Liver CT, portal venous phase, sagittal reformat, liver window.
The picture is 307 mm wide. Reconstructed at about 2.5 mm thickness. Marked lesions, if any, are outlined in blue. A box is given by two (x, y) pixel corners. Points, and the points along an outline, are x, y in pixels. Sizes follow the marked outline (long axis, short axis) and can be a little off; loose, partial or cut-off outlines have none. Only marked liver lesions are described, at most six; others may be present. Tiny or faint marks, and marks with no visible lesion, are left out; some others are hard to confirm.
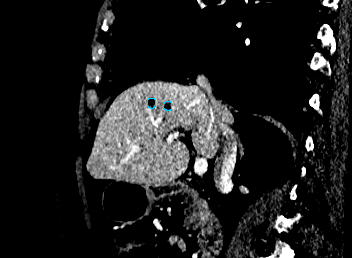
Description: Two marked liver lesions are seen on this plane. (1) Hypoattenuating focal lesion, 8 mm, in the liver, at (151, 102). (2) 7 mm hypoattenuating lesion in the liver, at (167, 105). At this size, both are too small to characterize.
Summary: Multiple liver lesions, up to 8 mm here.